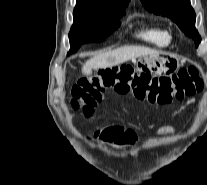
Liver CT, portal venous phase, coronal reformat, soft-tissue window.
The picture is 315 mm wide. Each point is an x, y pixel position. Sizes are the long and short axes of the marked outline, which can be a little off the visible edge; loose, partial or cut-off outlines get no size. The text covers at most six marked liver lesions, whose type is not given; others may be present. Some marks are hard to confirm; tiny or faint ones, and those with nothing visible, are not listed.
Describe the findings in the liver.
There is a rounded hypoattenuating lesion in the left hepatic lobe, measuring about 15 x 13 mm.
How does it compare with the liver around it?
Its attenuation is about 80 HU; the adjacent liver is about 115 HU.